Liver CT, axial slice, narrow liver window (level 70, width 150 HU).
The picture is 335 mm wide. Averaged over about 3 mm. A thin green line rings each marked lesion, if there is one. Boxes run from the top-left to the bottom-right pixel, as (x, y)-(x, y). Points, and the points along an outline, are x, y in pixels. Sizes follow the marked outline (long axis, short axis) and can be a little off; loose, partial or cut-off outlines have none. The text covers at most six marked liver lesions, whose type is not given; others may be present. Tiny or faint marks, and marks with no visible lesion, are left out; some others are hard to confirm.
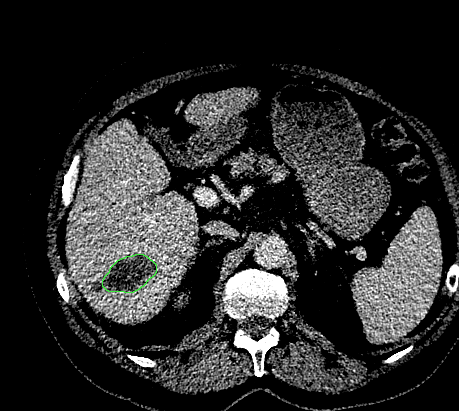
- Findings: There is an oval hypoattenuating lesion in the right liver lobe, toward the back, measuring about 41 x 25 mm.
- Appearance: Its attenuation is about 25 HU; the adjacent liver is about 85 HU.
- Impression: Oval hypoattenuating lesion, 4.1 cm, in the right liver lobe.